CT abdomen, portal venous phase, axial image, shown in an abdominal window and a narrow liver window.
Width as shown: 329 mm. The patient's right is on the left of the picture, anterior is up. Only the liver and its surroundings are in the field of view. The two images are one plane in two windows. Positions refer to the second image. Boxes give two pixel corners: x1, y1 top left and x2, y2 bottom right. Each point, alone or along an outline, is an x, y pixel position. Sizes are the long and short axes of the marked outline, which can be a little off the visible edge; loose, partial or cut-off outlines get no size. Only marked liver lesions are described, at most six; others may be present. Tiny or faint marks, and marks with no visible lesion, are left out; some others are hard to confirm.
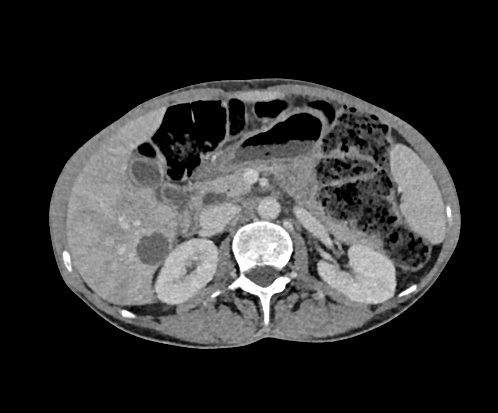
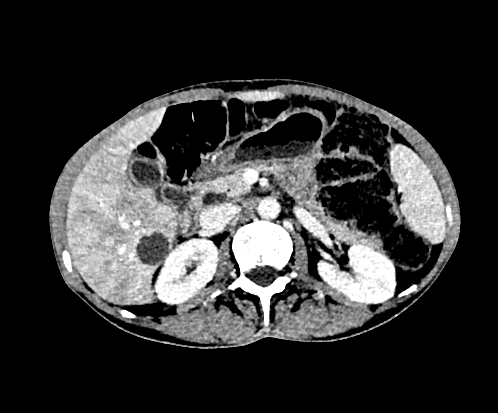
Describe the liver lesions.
Rounded hypoattenuating focal lesion in the right liver lobe, about 2.2 x 2.0 cm.
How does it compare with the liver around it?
It measures about 25 HU against about 100 HU in the liver around it. Its margin is well defined.
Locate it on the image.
Position: x1=137 y1=233 x2=168 y2=264.